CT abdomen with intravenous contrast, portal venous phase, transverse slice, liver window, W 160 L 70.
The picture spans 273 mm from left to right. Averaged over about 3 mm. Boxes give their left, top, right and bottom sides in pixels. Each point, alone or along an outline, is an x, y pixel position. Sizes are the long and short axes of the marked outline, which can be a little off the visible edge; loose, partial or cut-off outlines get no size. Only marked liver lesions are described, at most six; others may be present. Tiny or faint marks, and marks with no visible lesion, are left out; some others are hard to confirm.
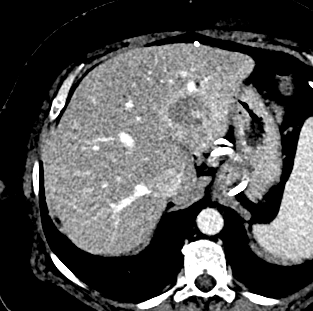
{"findings": "Hypoattenuating mass lesion in the left liver lobe, about 38 x 28 mm.", "appearance": "It measures about 70 HU against about 95 HU in the liver around it.", "position": "left=168, top=95, right=210, bottom=127.", "impression": "Hypoattenuating mass lesion in the left liver lobe, up to 3.8 cm here."}